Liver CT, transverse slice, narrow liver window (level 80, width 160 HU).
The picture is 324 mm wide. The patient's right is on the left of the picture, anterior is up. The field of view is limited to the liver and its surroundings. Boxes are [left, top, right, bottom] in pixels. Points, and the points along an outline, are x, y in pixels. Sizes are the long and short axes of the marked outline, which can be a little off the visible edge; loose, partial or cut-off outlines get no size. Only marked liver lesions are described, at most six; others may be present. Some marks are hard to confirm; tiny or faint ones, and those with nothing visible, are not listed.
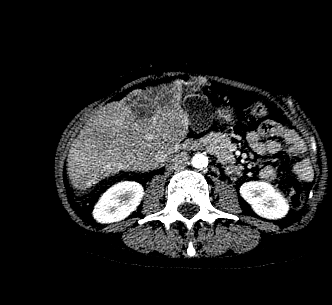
Findings: Hypoattenuating lesion in the liver, about 48 x 28 mm. It is hypoattenuating to the liver parenchyma by about 25 HU (55 versus 80 HU). Its edge follows 160,86 166,86 170,87 172,89 174,93 173,102 169,106 159,107 153,115 149,118 146,119 135,118 132,114 130,108 126,103 126,100 128,97 131,94 144,92.
Summary: Hypoattenuating lesion, 4.8 cm, in the liver.